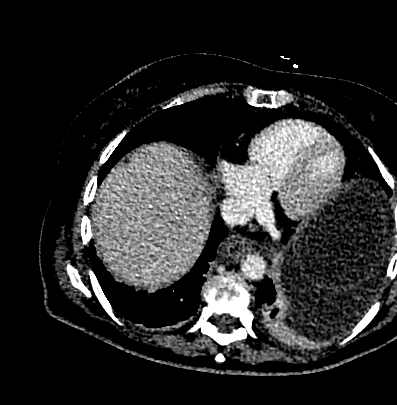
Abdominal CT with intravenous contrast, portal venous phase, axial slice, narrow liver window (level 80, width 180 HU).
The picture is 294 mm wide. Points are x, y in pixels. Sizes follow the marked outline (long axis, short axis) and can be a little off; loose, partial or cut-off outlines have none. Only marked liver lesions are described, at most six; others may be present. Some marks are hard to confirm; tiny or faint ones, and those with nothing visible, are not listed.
FINDINGS: A hypoattenuating focal lesion is seen in the liver; it measures about 3 mm on this slice. At this size it is too small to characterize. Location on the image: (126, 160).
Impression: Hypoattenuating focal lesion in the liver, 3 mm on this slice.